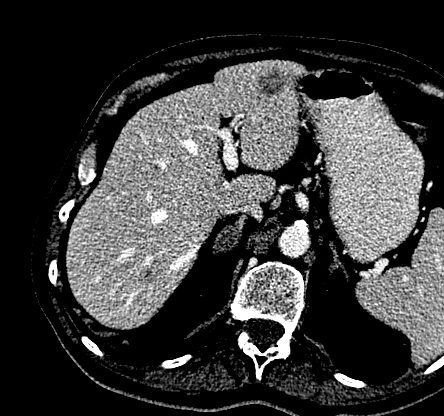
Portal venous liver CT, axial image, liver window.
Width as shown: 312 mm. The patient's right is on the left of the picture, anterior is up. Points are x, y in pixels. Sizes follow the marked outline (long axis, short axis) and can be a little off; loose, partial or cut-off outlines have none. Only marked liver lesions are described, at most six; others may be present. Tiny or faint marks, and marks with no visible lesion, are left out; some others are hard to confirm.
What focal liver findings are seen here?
Two focal liver lesions are marked on this slice. (1) Round hypoattenuating focal lesion in the left liver lobe, at (272, 83). This slice passes near its lower end. (2) Hypoattenuating lesion, 6 mm, in the right hepatic lobe, at (148, 273). At this size, lesion 2 is too small to characterize.
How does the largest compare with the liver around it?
Lesion 1's attenuation is about 70 HU; the adjacent liver is about 110 HU.